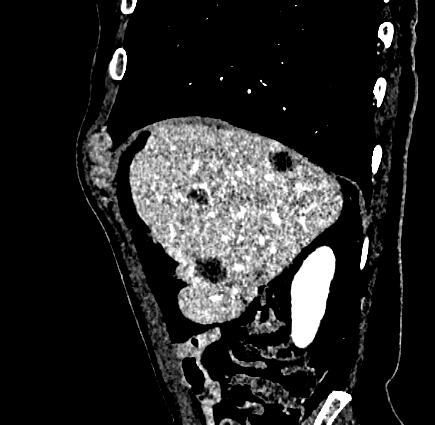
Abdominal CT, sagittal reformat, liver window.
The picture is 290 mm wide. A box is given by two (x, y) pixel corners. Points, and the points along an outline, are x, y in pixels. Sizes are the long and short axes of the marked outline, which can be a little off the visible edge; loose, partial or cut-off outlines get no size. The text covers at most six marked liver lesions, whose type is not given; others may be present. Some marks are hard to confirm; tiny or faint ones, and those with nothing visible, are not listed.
Findings: This plane shows three marked liver lesions. (1) 2.3 x 1.6 cm hypoattenuating lesion in the right hepatic lobe, outline (198, 258) (216, 258) (226, 270) (224, 280) (218, 281) (217, 283) (211, 283) (201, 277) (196, 271) (195, 266). (2) Hypoattenuating lesion, 1.5 x 1.4 cm, in the right lobe, posteriorly, outline (279, 150) (286, 150) (291, 156) (291, 166) (289, 169) (278, 170) (272, 163) (272, 156). (3) 1.4 x 1.1 cm hypoattenuating focal lesion in the right hepatic lobe, outline (196, 188) (203, 189) (207, 198) (206, 203) (197, 203) (190, 199) (188, 196) (189, 192). Lesion 1 is hypoattenuating to the liver parenchyma by about 105 HU (35 versus 140 HU).
Impression: Three liver lesions in the right lobe, the largest 2.3 cm on this plane. All are hypoattenuating to the liver.